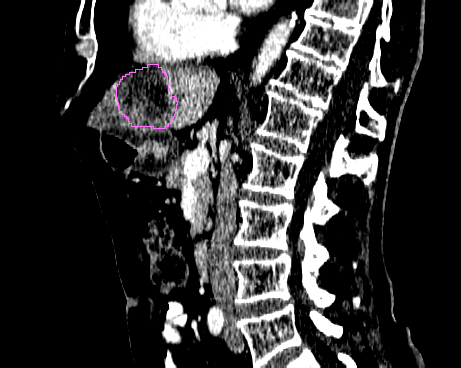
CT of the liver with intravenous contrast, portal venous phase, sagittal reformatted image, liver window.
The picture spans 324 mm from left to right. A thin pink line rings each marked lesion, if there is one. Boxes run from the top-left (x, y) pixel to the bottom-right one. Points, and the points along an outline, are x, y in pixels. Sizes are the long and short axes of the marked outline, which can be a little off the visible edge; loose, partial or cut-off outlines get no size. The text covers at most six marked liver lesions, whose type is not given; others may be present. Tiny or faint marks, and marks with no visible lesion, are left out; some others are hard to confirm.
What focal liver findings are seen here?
A hypoattenuating mass is seen in the left liver lobe; it measures about 4.6 x 4.4 cm on this plane.
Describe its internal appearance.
It measures about 55 HU against about 110 HU in the liver around it. It is partially enhancing.